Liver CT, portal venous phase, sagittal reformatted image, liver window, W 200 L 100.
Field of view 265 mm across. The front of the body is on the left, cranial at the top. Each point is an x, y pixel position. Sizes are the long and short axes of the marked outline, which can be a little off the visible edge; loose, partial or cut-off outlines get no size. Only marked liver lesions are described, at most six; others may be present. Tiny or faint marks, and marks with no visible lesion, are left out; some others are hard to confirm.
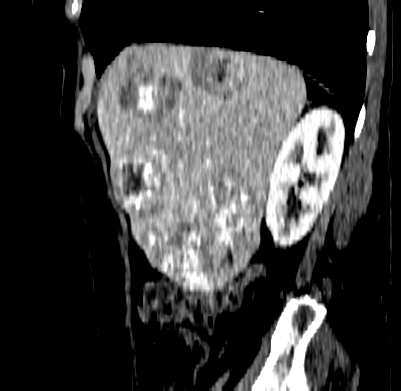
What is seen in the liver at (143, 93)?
Lesion with heterogeneous contrast enhancement in the liver. Its outline is notched, as when neighboring lesions touch.
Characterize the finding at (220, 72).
Hypoattenuating mass lesion in the liver, subcapsular, about 41 x 34 mm. It is hypoattenuating to the liver parenchyma by about 30 HU (100 versus 130 HU). It enhances unevenly, from about 65 to 140 HU.
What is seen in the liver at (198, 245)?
Large mass with heterogeneous contrast enhancement mostly in the right hepatic lobe. It ranges from about 75 to 190 HU. It could be a cluster of lesions or two adjacent lesions that have merged.